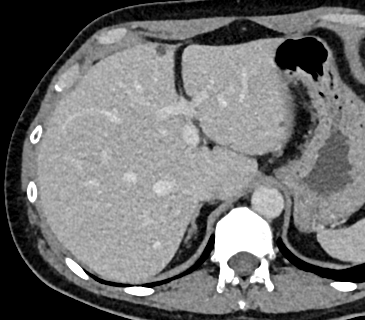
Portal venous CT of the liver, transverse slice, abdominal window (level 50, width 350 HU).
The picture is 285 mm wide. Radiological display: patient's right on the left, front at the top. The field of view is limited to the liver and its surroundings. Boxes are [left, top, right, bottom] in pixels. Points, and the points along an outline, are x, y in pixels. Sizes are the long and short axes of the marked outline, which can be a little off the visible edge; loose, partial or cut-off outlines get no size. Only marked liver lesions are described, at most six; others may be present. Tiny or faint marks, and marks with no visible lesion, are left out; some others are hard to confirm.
- Findings: This slice shows two marked liver lesions. (1) 9 mm hypoattenuating lesion in the liver, subcapsular, within [156, 45, 165, 55]. (2) 5 mm hypoattenuating focal lesion in the left lobe, within [279, 121, 285, 126]. Both are too small to characterize.
- Impression: Two liver lesions, the largest 9 mm on this slice.